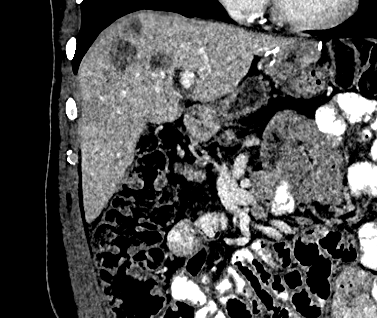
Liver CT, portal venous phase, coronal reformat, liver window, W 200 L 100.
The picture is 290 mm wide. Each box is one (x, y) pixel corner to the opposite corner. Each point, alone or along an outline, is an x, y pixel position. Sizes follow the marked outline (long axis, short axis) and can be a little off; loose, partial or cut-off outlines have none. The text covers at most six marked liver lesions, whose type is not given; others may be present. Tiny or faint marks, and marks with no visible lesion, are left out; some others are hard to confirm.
Findings: This plane shows two marked areas that join into one lesion outside it. (1a) Hypoattenuating part, 4.2 x 2.2 cm overall, in the right hepatic lobe, outline 130,18 138,19 141,24 140,33 132,39 137,48 137,54 131,63 125,69 121,70 113,65 111,62 109,57 109,51 112,43 117,38 122,37 124,35 123,25 127,19. (1b) 1.8 x 1.4 cm oval hypoattenuating part in the right liver lobe, outline 156,53 164,53 169,57 168,65 165,68 159,70 152,70 149,68 148,60 152,55. Part 1a's attenuation is about 65 HU; the adjacent liver is about 110 HU. It could be a cluster of lesions or two adjacent lesions that have merged.